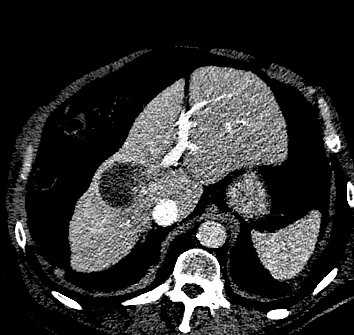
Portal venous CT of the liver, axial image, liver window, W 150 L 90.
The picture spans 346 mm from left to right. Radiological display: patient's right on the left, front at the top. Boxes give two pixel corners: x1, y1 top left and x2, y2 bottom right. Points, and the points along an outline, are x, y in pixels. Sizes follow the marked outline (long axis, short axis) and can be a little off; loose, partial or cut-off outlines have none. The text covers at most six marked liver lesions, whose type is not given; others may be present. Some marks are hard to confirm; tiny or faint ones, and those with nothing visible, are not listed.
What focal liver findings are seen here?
This slice shows a hypoattenuating mass lesion in the liver, about 53 by 44 mm.
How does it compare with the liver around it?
Its attenuation is about 40 HU; the adjacent liver is about 100 HU. It is well defined.
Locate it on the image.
Its bounding box is x1=99 y1=163 x2=152 y2=207.